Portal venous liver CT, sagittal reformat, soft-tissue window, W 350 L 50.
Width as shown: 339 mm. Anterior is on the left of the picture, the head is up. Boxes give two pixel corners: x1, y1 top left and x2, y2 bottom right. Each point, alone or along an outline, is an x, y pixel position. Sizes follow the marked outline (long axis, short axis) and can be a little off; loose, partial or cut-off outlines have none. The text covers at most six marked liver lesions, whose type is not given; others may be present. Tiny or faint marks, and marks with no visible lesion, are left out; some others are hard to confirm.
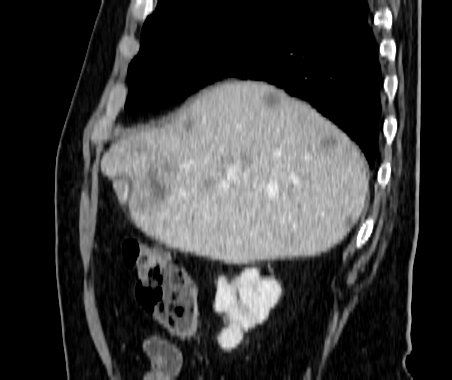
- Findings: There are at least seven marked areas on this plane; they are parts of at least six liver lesions. (1a) Hypoattenuating part in the liver, at (156, 179). (2) 1.5 x 1.3 cm round poorly enhancing, hypoattenuating lesion in the right lobe, outline 265,92 278,92 280,99 277,107 264,107 264,104 262,103 262,96 265,95. (3) Hypoattenuating, poorly enhancing focal lesion, 1.4 x 1.1 cm, in the right liver lobe, toward the back, outline 324,136 335,136 335,147 329,147 328,151 324,151 324,148 321,147 321,140 324,139. (4) 1.0 x 0.7 cm ovoid poorly enhancing, hypoattenuating lesion in the right lobe, toward the back, abutting the liver capsule, outline 346,216 352,216 352,227 344,227 344,220 346,219. (5) Hypoattenuating, poorly enhancing focal lesion, 1.0 x 0.8 cm, in the right lobe, outline 184,120 193,120 193,127 190,128 190,131 186,131 186,128 184,127. (6) Hypoattenuating lesion in the right lobe, at (244, 159).
- Appearance: Part 1a measures about 75 HU against about 105 HU in the liver around it. It is partially enhancing, ranging from about 30 to 100 HU. It may consist of adjoining lesions.
- Impression: Multiple liver lesions. All are hypoattenuating to the liver.